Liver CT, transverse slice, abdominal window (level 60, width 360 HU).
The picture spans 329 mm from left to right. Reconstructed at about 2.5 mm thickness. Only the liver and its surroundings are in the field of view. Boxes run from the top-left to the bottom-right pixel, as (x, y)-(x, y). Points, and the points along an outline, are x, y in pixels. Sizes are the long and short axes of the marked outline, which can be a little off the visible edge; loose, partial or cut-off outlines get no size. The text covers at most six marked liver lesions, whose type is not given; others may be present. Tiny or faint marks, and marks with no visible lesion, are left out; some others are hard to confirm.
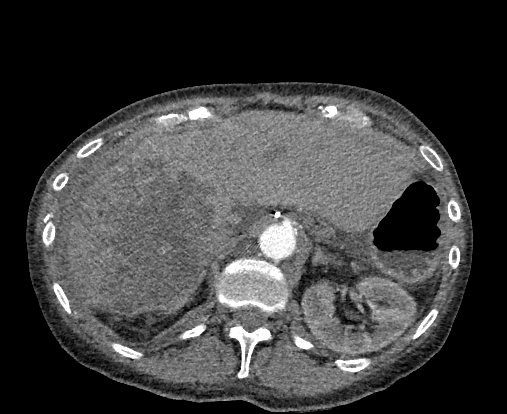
There is a large mass mostly in the right hepatic lobe. Location on the image: (158, 215).